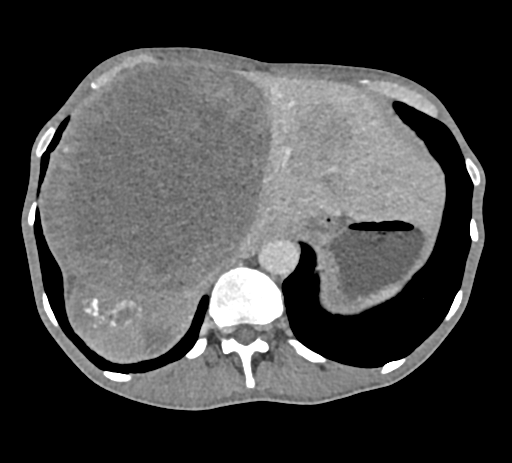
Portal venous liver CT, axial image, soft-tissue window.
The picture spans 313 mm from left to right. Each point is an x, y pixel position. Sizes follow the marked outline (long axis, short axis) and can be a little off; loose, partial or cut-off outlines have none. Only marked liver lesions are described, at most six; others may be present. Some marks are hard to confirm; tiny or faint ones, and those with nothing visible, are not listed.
Description: Two marked liver lesions are seen on this slice. (1) Hypoattenuating lesion, 186 by 123 mm, in the liver, at (162, 180). (2) Lobulated hypoattenuating lesion in the left hepatic lobe, 58 by 40 mm overall, at (321, 133). Lesion 1 measures about 40 HU against about 100 HU in the liver around it. It enhances only in part, measuring from about 20 to 80 HU.
IMPRESSION: Two liver lesions in both lobes, the largest 18.6 cm on this slice.